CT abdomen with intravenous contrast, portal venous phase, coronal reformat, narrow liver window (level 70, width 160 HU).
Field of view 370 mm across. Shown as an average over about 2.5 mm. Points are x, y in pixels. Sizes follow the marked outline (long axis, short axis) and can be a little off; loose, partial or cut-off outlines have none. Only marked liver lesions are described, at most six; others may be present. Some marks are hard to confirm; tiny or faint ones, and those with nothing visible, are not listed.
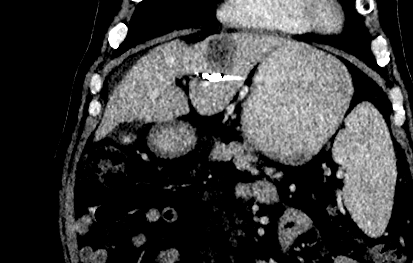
Description: There is a hypoattenuating, poorly enhancing mass lesion in the liver, measuring about 34 x 28 mm. It measures about 45 HU against about 85 HU in the liver around it.
IMPRESSION: Hypoattenuating, poorly enhancing mass lesion, 3.4 cm, in the liver.